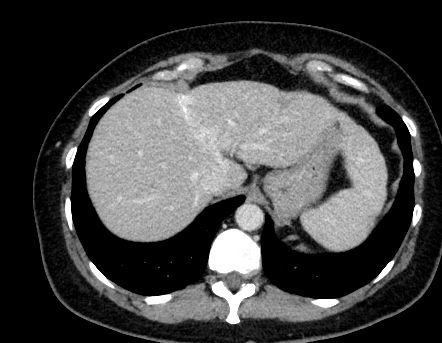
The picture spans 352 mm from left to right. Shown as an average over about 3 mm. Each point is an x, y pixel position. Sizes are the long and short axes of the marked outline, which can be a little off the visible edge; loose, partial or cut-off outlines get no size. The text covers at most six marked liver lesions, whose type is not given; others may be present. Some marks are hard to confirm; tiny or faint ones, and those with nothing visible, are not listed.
Abdominal CT, portal venous phase, axial image, soft-tissue window.
On this image: A round hypoattenuating focal lesion is seen in the left liver lobe; it measures about 10 by 10 mm on this slice. It is hypoattenuating to the liver parenchyma by about 30 HU (80 versus 110 HU). Location on the image: (283, 101).
IMPRESSION: Round hypoattenuating focal lesion in the left liver lobe, 1.0 cm on this slice.